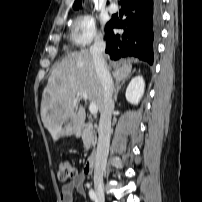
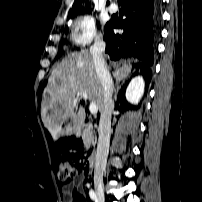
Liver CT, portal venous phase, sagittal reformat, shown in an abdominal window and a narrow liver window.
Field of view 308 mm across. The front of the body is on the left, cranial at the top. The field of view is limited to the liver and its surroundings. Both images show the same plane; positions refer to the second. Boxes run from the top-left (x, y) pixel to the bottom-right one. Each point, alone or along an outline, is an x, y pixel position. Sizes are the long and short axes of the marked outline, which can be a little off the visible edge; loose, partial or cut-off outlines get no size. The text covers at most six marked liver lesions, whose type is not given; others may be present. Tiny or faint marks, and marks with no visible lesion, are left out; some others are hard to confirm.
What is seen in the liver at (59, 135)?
Hypoattenuating lesion in the liver, subcapsular.
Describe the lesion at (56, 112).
Large slightly hypoattenuating mass mostly in the left hepatic lobe. It measures about 75 HU against about 90 HU in the liver around it. It could be a cluster of lesions or two adjacent lesions that have merged.